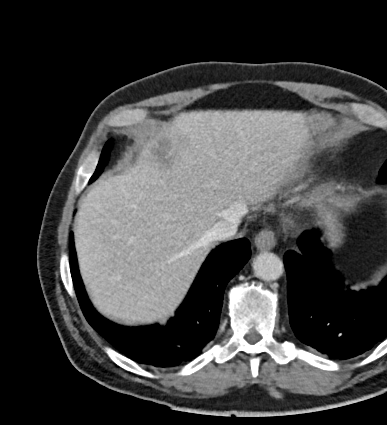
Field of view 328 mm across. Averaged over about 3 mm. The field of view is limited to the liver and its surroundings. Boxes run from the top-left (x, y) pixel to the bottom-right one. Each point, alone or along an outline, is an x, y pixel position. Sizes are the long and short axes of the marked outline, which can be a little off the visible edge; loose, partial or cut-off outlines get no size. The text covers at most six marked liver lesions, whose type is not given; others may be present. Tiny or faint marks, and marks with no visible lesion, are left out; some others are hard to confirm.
CT abdomen with intravenous contrast, portal venous phase, transverse slice, soft-tissue window, W 400 L 50.
A rounded hypoattenuating lesion is seen in the liver. This slice passes near its upper end. It measures about 70 HU against about 105 HU in the liver around it. Location on the image: (163, 150).